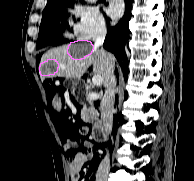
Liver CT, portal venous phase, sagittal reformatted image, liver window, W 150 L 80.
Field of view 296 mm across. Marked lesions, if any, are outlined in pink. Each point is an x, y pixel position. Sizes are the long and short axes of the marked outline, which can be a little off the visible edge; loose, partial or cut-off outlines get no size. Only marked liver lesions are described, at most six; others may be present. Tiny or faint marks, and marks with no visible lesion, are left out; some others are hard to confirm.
- Findings: Two focal liver lesions are marked on this plane. (1) Ovoid hypoattenuating lesion, 39 x 26 mm, in the left liver lobe, at (77, 50). (2) 29 x 21 mm oval hypoattenuating focal lesion in the left lobe, at (50, 67).
- Appearance: Lesion 1 measures about 70 HU against about 100 HU in the liver around it.
- Impression: Multiple liver lesions in the left lobe, up to 3.9 cm here.